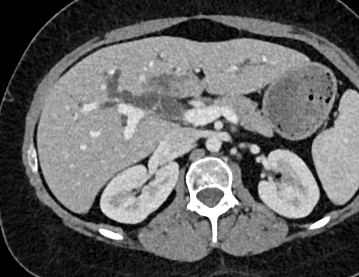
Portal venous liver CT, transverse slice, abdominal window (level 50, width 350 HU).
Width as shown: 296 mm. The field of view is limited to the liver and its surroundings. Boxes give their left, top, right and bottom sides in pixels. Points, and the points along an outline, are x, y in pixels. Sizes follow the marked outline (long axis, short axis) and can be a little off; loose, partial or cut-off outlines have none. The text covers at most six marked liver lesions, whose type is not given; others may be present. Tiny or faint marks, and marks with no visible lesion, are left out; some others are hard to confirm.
On this image: Hypoattenuating lesion in the liver. It is hypoattenuating to the liver parenchyma by about 35 HU (60 versus 95 HU). It enhances only in part, measuring from about 25 to 95 HU. Position: (164, 85).
IMPRESSION: Hypoattenuating lesion in the liver on this slice.